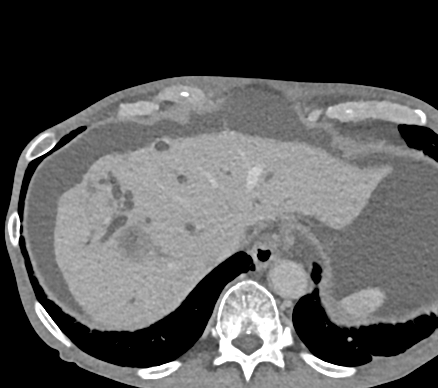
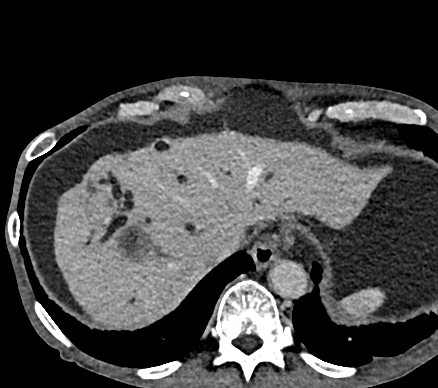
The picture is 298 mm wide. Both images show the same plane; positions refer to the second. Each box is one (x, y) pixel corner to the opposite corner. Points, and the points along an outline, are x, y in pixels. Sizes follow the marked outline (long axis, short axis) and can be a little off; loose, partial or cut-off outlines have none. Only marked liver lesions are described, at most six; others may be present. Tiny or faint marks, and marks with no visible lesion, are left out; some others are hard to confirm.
Portal venous CT of the liver, axial slice, soft-tissue window, then liver window.
Findings: Two marked liver lesions are seen on this slice. (1) Ovoid poorly enhancing, hypoattenuating mass lesion, in the right liver lobe, at (134, 242). It is larger on the slices above. (2) Hypoattenuating focal lesion, 0.6 cm, in the right liver lobe, within (88, 184) to (95, 192). Lesion 2 is too small to characterize. Lesion 1's attenuation is about 55 HU; the adjacent liver is about 95 HU.
Conclusion: Two liver lesions in the right lobe on this slice.